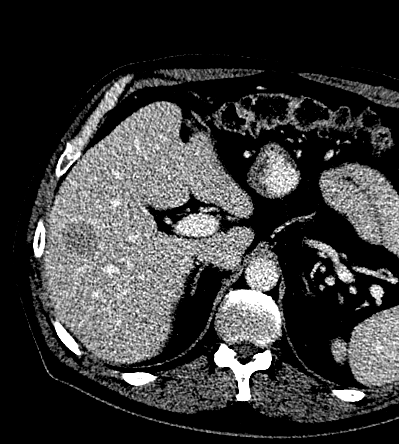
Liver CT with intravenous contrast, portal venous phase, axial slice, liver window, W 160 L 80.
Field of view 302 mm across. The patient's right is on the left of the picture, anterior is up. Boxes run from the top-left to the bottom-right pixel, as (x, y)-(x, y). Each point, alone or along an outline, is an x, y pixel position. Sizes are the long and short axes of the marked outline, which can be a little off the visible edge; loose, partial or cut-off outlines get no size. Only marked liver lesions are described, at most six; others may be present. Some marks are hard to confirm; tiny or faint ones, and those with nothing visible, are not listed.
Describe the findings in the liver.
Round hypoattenuating lesion in the right liver lobe, about 28 by 24 mm.
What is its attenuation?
It measures about 75 HU against about 100 HU in the liver around it.
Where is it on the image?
Its outline runs through (81, 222) (90, 225) (97, 238) (96, 249) (92, 254) (88, 256) (79, 254) (69, 249) (63, 237) (64, 230) (70, 224).